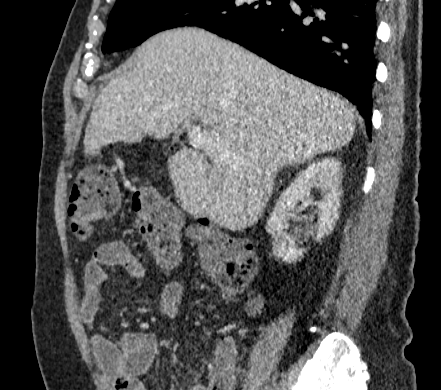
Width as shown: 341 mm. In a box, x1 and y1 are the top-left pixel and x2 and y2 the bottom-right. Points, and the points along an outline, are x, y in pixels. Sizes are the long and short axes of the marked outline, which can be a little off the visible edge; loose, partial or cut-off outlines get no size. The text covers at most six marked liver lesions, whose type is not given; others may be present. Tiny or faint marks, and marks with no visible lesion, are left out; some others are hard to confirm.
Liver CT with intravenous contrast, portal venous phase, sagittal reconstruction, soft-tissue window, W 400 L 40.
- Findings: A hypoattenuating lesion is seen in the liver.
- Appearance: Its attenuation is about 65 HU; the adjacent liver is about 100 HU.
- Position: It lies at (125, 70).
- Impression: Hypoattenuating lesion in the liver.